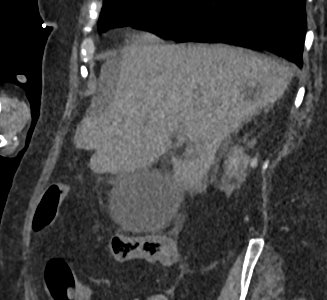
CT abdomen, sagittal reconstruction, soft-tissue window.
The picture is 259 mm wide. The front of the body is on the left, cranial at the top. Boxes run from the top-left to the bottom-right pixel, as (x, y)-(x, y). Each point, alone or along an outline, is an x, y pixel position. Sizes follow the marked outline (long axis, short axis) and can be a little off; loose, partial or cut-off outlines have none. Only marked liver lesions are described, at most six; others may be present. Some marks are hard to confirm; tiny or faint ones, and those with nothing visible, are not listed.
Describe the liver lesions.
There is a hypoattenuating lesion in the right hepatic lobe, toward the back, measuring about 1.8 x 1.7 cm.
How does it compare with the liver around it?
Its attenuation is about 10 HU; the adjacent liver is about 50 HU.
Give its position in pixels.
Outline: (248, 81) (257, 81) (262, 86) (261, 94) (254, 101) (244, 99) (241, 94) (241, 87) (243, 83).